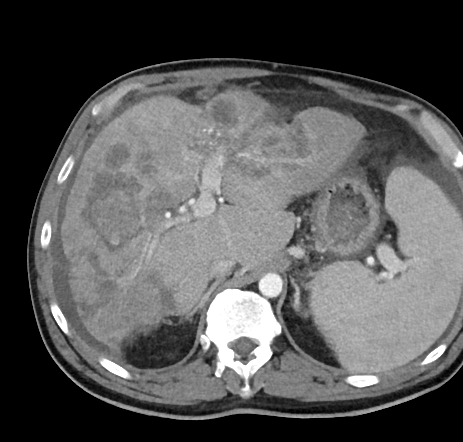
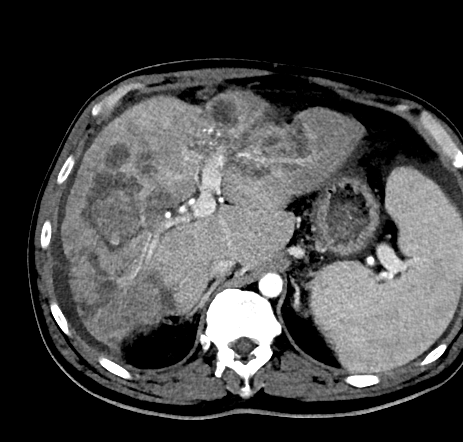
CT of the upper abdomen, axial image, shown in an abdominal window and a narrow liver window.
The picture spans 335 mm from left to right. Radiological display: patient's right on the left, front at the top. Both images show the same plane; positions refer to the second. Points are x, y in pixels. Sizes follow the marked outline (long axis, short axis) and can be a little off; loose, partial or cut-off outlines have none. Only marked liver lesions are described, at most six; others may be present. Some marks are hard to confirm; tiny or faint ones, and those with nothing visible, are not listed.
- Findings: This slice shows at least five marked areas, which belong to at least two liver lesions. (1a) Large lobulated slightly hypoattenuating part, in the right hepatic lobe, at (108, 301). (1b) Hypoattenuating part, 79 x 68 mm overall, mostly in the right hepatic lobe, at (114, 210). (1c) Large hypoattenuating part, in the left liver lobe, at (272, 142). (2) 24 x 21 mm round hypoattenuating focal lesion in the left liver lobe, at (223, 112). (1d) Oval hypoattenuating part, 19 x 14 mm, in the liver, at (145, 162).
- Appearance: Part 1a's attenuation is about 60 HU; the adjacent liver is about 75 HU. It may consist of adjoining lesions.
- Impression: Multiple liver lesions in both lobes. All are hypoattenuating to the liver.